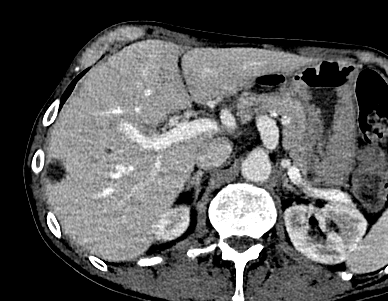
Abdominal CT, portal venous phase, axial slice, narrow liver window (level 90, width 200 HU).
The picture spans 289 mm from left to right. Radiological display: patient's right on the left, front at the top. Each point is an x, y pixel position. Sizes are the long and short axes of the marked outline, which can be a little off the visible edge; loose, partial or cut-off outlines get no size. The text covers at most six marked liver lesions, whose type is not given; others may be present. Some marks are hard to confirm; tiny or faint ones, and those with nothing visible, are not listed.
On this image: Two marked liver lesions are seen on this slice. (1) Round hypoattenuating lesion, 18 x 16 mm, in the right lobe, at (54, 172). (2) Hypoattenuating lesion, 4 mm, in the right lobe, at (109, 151). Lesion 2 is too small to characterize. Lesion 1 measures about 15 HU against about 115 HU in the liver around it. It is well defined.
IMPRESSION: Multiple liver lesions in the right lobe, up to 1.8 cm here.